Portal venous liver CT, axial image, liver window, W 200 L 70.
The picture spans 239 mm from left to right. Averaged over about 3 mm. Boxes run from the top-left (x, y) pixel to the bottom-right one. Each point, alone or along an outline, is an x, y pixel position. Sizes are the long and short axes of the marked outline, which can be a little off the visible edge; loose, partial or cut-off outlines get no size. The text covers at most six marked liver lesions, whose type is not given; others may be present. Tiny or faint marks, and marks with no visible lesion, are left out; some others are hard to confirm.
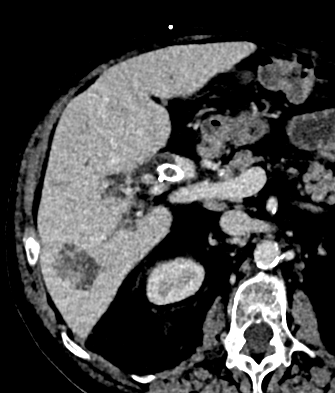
Hypoattenuating lesion in the right lobe, toward the back, about 37 x 30 mm. It is hypoattenuating to the liver parenchyma by about 50 HU (55 versus 105 HU). It is partially enhancing, ranging from about 30 to 85 HU. Location on the image: (53, 243) to (100, 290).